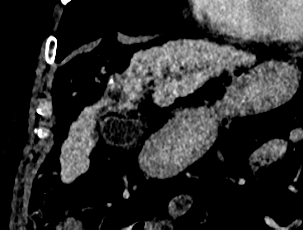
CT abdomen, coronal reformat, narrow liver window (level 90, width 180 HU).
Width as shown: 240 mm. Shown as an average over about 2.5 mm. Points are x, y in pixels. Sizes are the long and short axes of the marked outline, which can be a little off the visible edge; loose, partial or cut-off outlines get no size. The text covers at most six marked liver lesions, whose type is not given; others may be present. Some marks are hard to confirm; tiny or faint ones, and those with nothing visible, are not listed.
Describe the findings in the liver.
A hypoattenuating lesion is seen in the liver.
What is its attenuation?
It measures about 35 HU against about 90 HU in the liver around it.
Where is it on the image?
Location on the image: (116, 99).